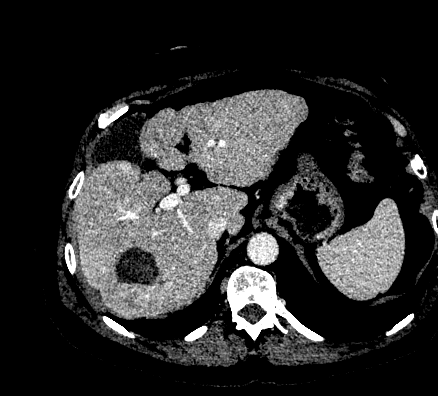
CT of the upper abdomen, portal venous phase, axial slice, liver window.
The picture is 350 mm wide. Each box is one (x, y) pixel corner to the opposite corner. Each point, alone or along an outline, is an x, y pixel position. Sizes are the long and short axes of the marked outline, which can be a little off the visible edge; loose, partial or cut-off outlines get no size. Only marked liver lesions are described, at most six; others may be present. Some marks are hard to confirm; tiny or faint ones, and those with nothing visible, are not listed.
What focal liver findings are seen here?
A hypoattenuating lesion is seen in the right lobe, toward the back; it measures about 3.5 x 2.9 cm on this slice.
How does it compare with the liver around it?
Its attenuation is about 30 HU; the adjacent liver is about 105 HU. It is well defined.
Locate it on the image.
Its edge follows 131,248 137,248 147,252 153,257 158,270 158,275 152,283 140,284 118,280 116,275 117,261 121,254.